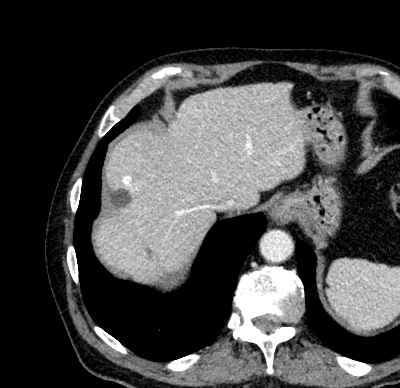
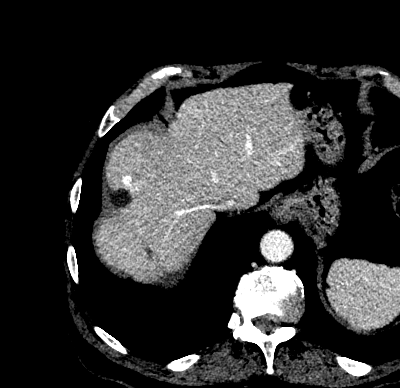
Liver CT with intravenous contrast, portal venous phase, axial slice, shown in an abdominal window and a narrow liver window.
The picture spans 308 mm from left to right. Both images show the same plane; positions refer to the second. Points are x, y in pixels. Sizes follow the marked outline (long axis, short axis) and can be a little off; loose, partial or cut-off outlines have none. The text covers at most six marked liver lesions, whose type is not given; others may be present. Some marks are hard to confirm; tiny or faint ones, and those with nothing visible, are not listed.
On this image: Hypoattenuating lesion in the right liver lobe, about 18 x 14 mm. It measures about 15 HU against about 120 HU in the liver around it. Its margin is well defined.
Summary: Hypoattenuating lesion in the right liver lobe, up to 1.8 cm here.